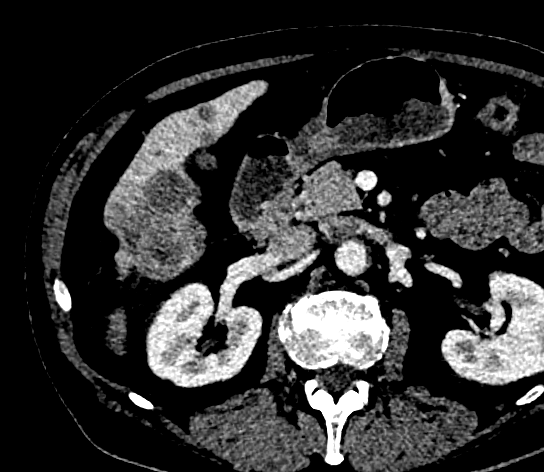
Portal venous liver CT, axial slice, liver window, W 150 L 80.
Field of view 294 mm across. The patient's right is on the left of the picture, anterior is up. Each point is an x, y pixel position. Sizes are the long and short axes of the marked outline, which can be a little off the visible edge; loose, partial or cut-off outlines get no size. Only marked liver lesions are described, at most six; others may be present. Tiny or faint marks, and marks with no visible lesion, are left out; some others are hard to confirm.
This slice shows three marked areas, which belong to two liver lesions. (1a) Part, 60 by 54 mm, in the right hepatic lobe, at (158, 235). (1b) Part in the right hepatic lobe, toward the back, abutting the liver capsule, at (115, 334). (2) Rounded hypoattenuating lesion, 10 by 10 mm, in the liver, subcapsular, at (206, 112). Part 1a enhances only in part, measuring from about 35 to 90 HU.